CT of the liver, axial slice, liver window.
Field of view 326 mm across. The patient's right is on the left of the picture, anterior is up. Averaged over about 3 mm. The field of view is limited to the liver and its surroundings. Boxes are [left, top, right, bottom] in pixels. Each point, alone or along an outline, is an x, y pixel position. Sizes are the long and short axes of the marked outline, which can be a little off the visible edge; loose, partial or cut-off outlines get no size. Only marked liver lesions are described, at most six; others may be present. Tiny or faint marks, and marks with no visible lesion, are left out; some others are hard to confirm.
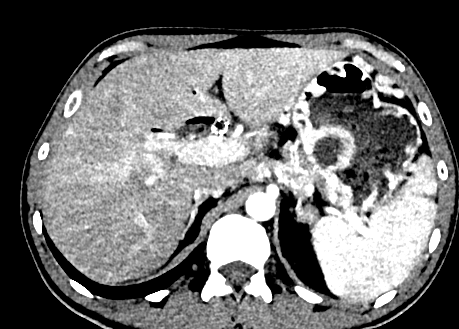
- Findings: A slightly hypoattenuating lesion is seen in the right lobe, toward the front.
- Appearance: Its attenuation is about 75 HU; the adjacent liver is about 90 HU.
- Position: It lies at (114, 105).
- Impression: Slightly hypoattenuating lesion in the right lobe on this slice.